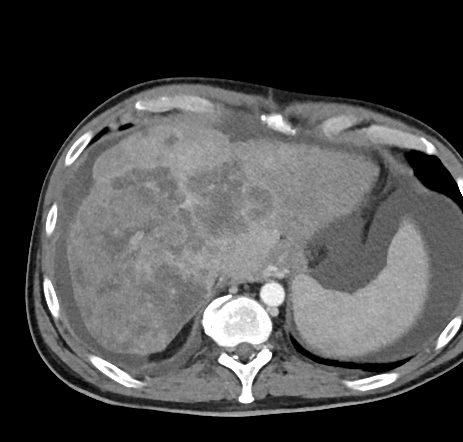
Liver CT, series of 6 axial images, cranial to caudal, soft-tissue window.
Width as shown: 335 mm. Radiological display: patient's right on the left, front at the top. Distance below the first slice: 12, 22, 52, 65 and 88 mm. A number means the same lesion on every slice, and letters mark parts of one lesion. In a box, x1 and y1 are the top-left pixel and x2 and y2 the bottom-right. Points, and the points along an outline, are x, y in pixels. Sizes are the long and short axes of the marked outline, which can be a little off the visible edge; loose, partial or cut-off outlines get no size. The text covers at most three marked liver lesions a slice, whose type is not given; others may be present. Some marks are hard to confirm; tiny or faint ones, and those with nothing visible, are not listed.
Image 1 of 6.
This slice shows at least three marked liver lesions. (1) Large hypoattenuating lesion, in the liver, at (228, 203). (2) Hypoattenuating focal lesion, 1.0 x 0.8 cm, in the liver, within x1=165 y1=135 x2=177 y2=145. (3) 0.5 cm hypoattenuating lesion in the liver, within x1=141 y1=128 x2=147 y2=134. At this size, lesion 3 is too small to characterize. Lesion 1 is hypoattenuating to the liver parenchyma by about 25 HU (50 versus 75 HU). It could be a cluster of lesions or two adjacent lesions that have merged.
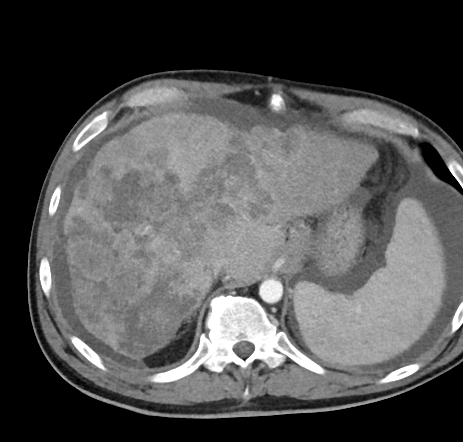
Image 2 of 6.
This slice shows three marked areas, which belong to two liver lesions. (1a) Large hypoattenuating part, in the liver, at (115, 300). (1b) Slightly hypoattenuating part in the left liver lobe, at (287, 143). (4) Round hypoattenuating lesion, 1.0 x 0.8 cm, in the right lobe, within x1=78 y1=184 x2=88 y2=196. Part 1a is hypoattenuating to the liver parenchyma by about 30 HU (55 versus 85 HU). It may consist of adjoining lesions.
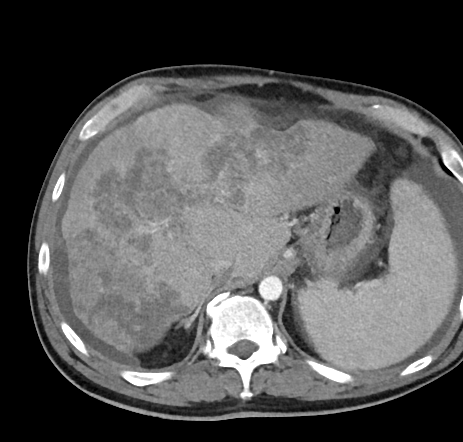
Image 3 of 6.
This slice shows three marked areas that join into one lesion outside it. (1a) 9.8 x 5.3 cm hypoattenuating part in the right hepatic lobe, within x1=71 y1=229 x2=187 y2=345. (1b) Hypoattenuating part, 8.5 x 7.6 cm overall, mainly in the right lobe, outline 141,147 165,149 173,183 198,199 178,211 188,227 184,235 171,230 167,219 142,218 137,222 134,230 151,236 149,264 123,237 99,223 90,195 104,170 114,168 123,173. (1c) Large lobulated hypoattenuating part, in the left lobe, at (270, 147). Part 1a measures about 55 HU against about 80 HU in the liver around it.
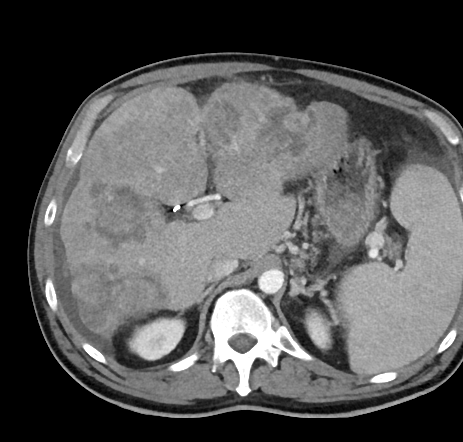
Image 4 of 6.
This slice shows at least five marked areas, which belong to at least three liver lesions. (1a) Hypoattenuating part, 7.2 x 4.8 cm, in the right hepatic lobe, within x1=72 y1=264 x2=167 y2=328. (1b) Hypoattenuating part, 5.6 x 4.2 cm, in the right hepatic lobe, within x1=90 y1=182 x2=147 y2=248. (1c) Hypoattenuating part in the left lobe, at (280, 135). Part 1a measures about 60 HU against about 85 HU in the liver around it.
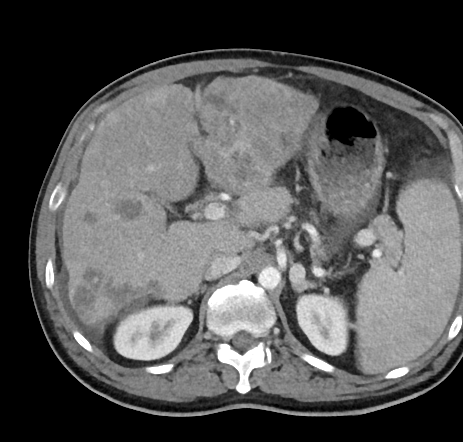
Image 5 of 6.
This slice shows at least six marked areas, which belong to at least three liver lesions. (1a) Large hypoattenuating part in the right liver lobe, at (95, 283). This slice passes near its lower end. (5) Heterogeneous mass lesion in the left liver lobe, at (222, 124). (1b) Hypoattenuating part in the right lobe, at (127, 209). This slice passes near its lower end. Part 1a measures about 55 HU against about 85 HU in the liver around it. It may consist of adjoining lesions.
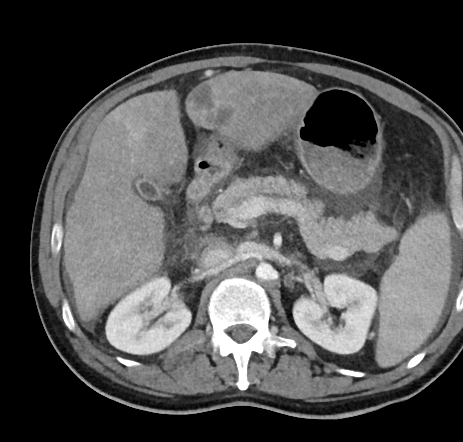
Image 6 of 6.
Two focal liver lesions are marked on this slice. (5) Hypoattenuating lesion in the left lobe, 3.4 x 1.8 cm overall, outline 203,85 208,86 210,89 214,110 218,108 231,109 232,112 230,119 225,125 216,126 209,123 207,120 209,112 205,109 197,108 194,106 192,100 193,93 198,87. (6) Faintly hypoattenuating lesion in the liver, at (173, 172). Lesion 5 measures about 35 HU against about 70 HU in the liver around it. It may consist of adjoining lesions.
Summary: These slices show eight marked liver lesions in both lobes.